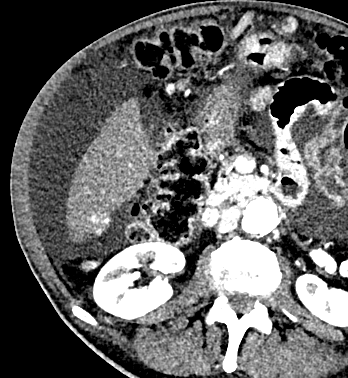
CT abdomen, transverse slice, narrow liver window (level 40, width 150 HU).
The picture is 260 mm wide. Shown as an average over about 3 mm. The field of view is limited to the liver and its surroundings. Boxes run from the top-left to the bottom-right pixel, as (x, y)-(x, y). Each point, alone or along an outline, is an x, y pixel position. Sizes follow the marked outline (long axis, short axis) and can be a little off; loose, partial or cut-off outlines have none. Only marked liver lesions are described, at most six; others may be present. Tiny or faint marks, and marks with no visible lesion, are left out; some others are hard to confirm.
{"findings": "There is a hyperattenuating lesion in the right liver lobe.", "appearance": "It measures about 65 HU against about 45 HU in the liver around it.", "position": "It lies at (100, 224).", "impression": "Hyperattenuating lesion in the right liver lobe."}